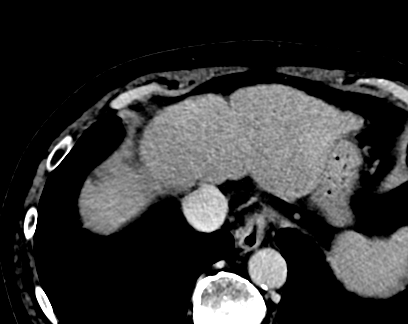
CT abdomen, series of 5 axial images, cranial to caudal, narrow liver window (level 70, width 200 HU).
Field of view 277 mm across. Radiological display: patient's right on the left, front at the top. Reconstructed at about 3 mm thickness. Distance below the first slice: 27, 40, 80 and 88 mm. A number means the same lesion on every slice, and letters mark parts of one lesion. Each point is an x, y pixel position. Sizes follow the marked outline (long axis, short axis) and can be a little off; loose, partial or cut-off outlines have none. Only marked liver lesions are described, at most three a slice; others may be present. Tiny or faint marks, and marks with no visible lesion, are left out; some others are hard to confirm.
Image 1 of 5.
No liver lesion is outlined on this slice. The liver measures about 85 HU.
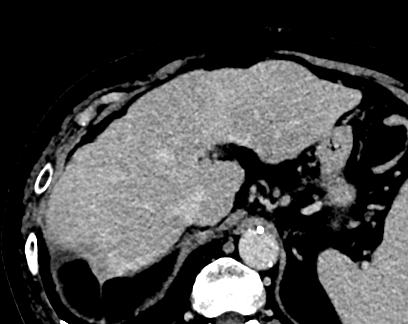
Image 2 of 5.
(1) This slice shows a hypoattenuating lesion in the right lobe, posteriorly, about 0.6 cm. At this size it is too small to characterize. Position: (88, 249).
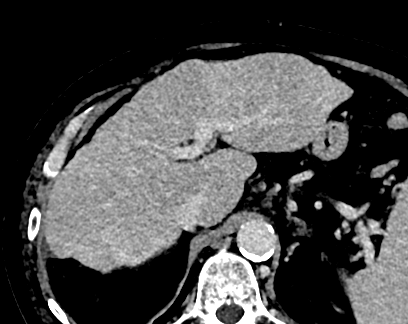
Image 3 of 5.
No liver lesion is outlined on this slice. Liver attenuation is about 90 HU.
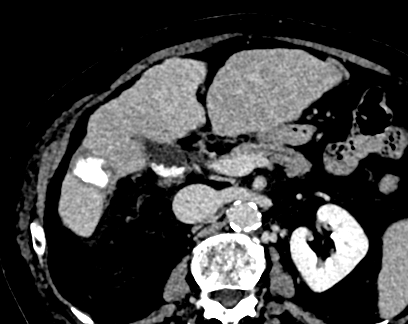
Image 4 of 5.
(2) A heterogeneous lesion is seen in the right hepatic lobe, subcapsular; it measures about 3.5 x 2.5 cm on this slice. A markedly hyperattenuating focus of over 500 HU lies within it.
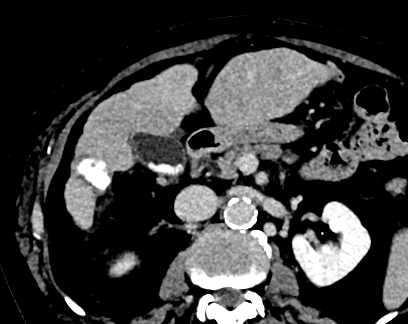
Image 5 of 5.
(2) There is an oval markedly hyperattenuating lesion in the right hepatic lobe, abutting the liver capsule, measuring about 2.8 x 1.9 cm. It is heterogeneous. It contains markedly hyperattenuating material (over 300 HU).
Conclusion: Two liver lesions are marked in the scan in the right lobe.